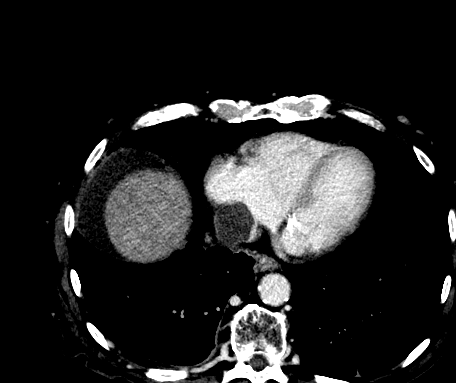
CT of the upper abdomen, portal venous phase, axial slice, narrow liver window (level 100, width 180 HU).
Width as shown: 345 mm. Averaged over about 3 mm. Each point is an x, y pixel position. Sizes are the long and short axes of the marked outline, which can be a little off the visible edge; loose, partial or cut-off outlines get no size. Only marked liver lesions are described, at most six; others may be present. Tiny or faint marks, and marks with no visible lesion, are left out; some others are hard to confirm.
Findings: A round hypoattenuating, poorly enhancing lesion is seen in the liver. It is larger on the slices below. It measures about 45 HU against about 95 HU in the liver around it. Position: (235, 223).
Summary: Round hypoattenuating, poorly enhancing lesion in the liver on this slice.